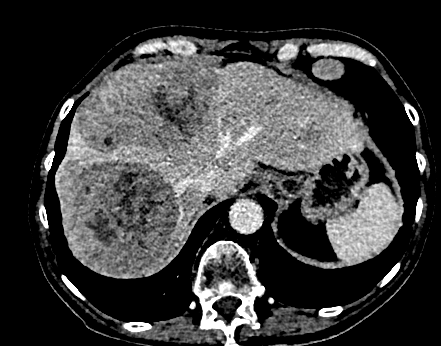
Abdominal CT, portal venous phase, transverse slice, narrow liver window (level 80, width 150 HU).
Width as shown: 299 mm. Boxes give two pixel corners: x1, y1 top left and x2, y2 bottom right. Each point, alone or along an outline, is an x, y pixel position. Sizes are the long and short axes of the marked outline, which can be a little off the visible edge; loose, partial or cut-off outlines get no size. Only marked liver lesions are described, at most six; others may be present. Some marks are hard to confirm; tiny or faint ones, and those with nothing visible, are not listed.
This slice shows at least three marked areas, which belong to at least two liver lesions. (1a) Large hypoattenuating part, in the liver, at (166, 114). (1b) Large hypoattenuating part, mainly in the right lobe, at (126, 199). (2) Round hypoattenuating focal lesion, in the left hepatic lobe, at (311, 137). It is larger on the slices below. Part 1a's attenuation is about 75 HU; the adjacent liver is about 95 HU.